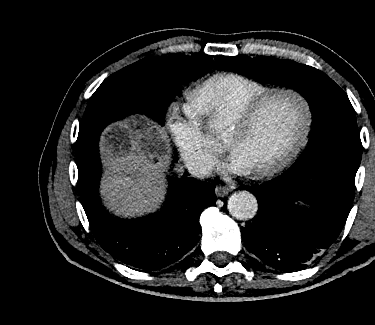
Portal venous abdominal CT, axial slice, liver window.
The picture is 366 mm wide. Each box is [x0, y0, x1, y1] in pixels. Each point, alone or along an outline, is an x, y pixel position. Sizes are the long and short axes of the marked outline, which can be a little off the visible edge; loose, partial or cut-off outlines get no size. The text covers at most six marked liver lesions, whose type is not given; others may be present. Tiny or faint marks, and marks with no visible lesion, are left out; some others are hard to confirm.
- Findings: There is a large poorly enhancing, hypoattenuating mass mainly in the right lobe. This slice passes near its upper end.
- Appearance: Its attenuation is about 45 HU; the adjacent liver is about 75 HU.
- Position: (139, 132).
- Impression: Large poorly enhancing, hypoattenuating mass mainly in the right lobe on this slice.